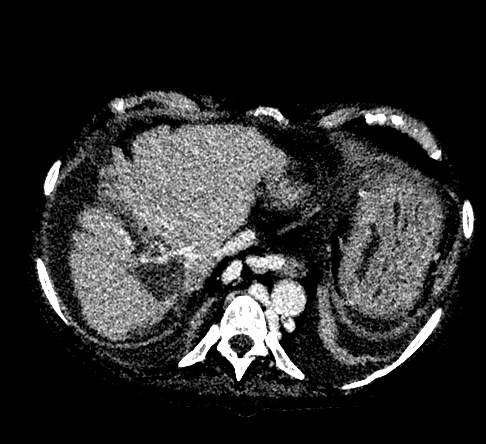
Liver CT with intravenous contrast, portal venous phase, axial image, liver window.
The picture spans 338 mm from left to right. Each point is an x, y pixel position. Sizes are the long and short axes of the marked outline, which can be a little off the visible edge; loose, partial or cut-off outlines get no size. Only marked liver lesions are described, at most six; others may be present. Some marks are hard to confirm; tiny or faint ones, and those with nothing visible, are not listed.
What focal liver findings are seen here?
Rounded poorly enhancing, hypoattenuating mass in the right lobe, about 34 by 32 mm.
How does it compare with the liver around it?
It measures about 50 HU against about 95 HU in the liver around it.